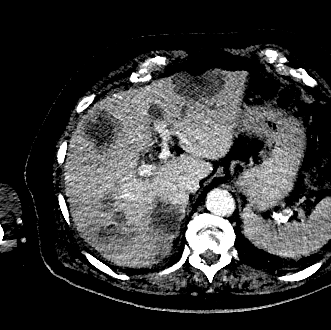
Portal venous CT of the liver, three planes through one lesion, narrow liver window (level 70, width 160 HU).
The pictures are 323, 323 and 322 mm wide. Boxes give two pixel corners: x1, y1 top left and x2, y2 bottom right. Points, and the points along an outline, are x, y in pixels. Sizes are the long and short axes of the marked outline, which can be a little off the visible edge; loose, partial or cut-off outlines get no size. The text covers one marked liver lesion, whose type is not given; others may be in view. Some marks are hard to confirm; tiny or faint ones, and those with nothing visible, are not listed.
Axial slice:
A hypoattenuating mass is seen in the left hepatic lobe. It measures about 30 HU against about 75 HU in the liver around it. It is heterogeneous. Position: (198, 84).
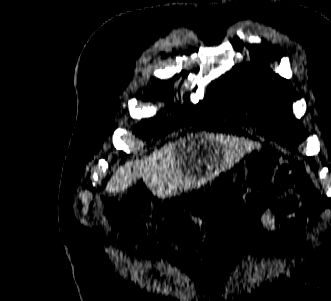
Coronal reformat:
51 by 46 mm. Its bounding box is x1=173 y1=133 x2=223 y2=179.
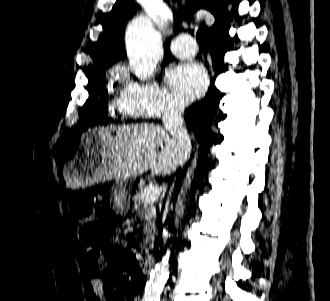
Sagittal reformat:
Position: (83, 159).
Conclusion: Hypoattenuating mass in the left hepatic lobe.